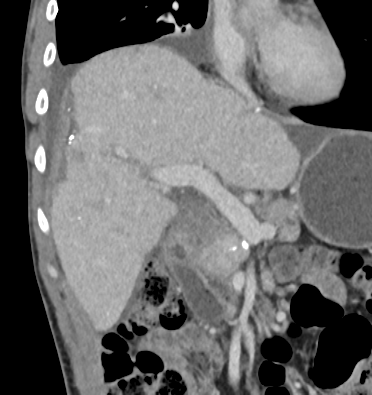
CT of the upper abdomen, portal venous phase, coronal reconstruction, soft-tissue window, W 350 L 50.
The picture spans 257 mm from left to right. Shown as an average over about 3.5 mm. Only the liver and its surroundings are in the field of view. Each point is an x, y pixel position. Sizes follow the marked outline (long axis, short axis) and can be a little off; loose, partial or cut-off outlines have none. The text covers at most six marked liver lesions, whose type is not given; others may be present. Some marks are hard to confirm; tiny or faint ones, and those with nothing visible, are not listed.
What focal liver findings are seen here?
Round hypoattenuating lesion in the right lobe, about 11 by 9 mm.
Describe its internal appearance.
It measures about 80 HU against about 105 HU in the liver around it.
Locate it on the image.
Position: (78, 156).